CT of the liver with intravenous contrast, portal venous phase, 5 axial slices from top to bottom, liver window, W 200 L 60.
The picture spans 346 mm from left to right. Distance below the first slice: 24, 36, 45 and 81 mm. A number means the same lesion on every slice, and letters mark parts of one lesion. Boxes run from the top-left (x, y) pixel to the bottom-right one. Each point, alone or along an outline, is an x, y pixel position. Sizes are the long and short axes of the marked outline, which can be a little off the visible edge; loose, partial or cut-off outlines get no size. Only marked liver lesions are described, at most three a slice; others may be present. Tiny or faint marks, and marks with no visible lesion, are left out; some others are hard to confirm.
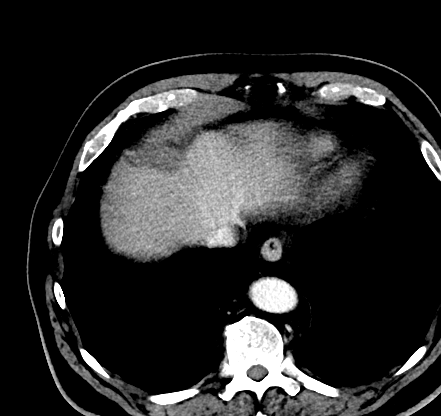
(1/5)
No liver lesion is outlined on this slice. The liver measures about 85 HU.
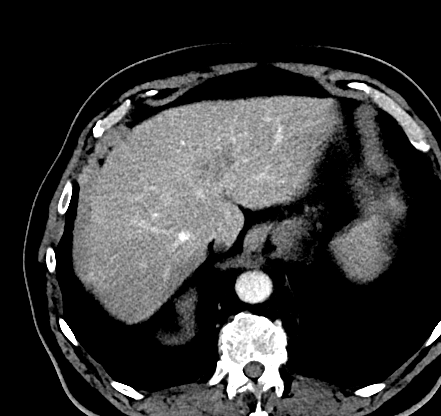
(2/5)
(1) This slice shows an oval hypoattenuating lesion in the left lobe, about 34 x 20 mm. It measures about 70 HU against about 90 HU in the liver around it. Position: (197, 148) to (233, 181).
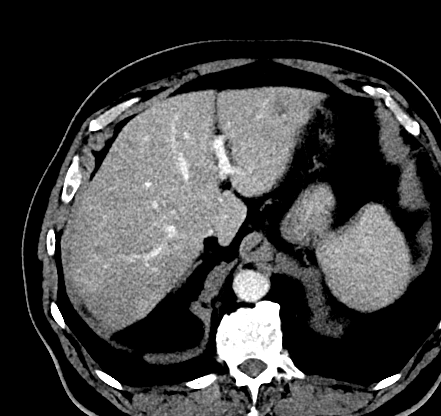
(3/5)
At least two marked liver lesions are seen on this slice. (2) Ovoid hypoattenuating lesion, 14 x 10 mm, in the left lobe, within (272, 104) to (288, 115). (3) Hypoattenuating lesion, in the right liver lobe, at (98, 248). Lesion 2's attenuation is about 55 HU; the adjacent liver is about 80 HU.
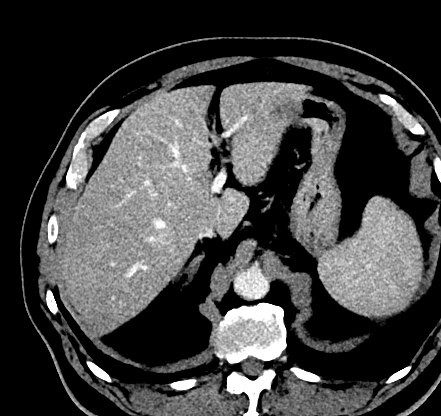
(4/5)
(2) Hypoattenuating lesion in the left hepatic lobe. It measures about 50 HU against about 80 HU in the liver around it. It lies at (283, 112).
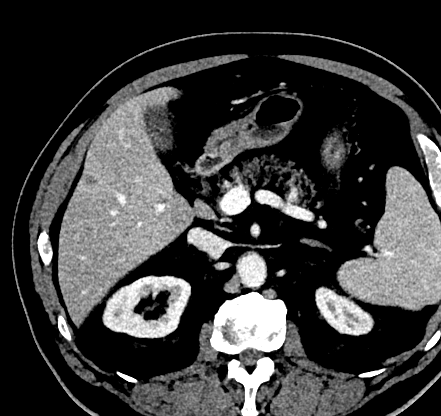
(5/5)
(4) A hypoattenuating lesion is seen in the right liver lobe; it measures about 9 x 7 mm on this slice. It is too small to characterize. Position: (85, 176) to (96, 184).
Conclusion: The scan holds four marked liver lesions in both lobes.